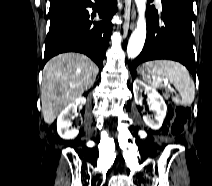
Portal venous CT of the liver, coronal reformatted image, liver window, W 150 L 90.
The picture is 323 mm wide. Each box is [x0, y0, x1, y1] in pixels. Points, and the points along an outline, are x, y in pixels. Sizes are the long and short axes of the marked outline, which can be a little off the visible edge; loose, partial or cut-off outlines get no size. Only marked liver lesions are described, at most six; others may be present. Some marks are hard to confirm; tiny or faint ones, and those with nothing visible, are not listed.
FINDINGS: This plane shows two marked liver lesions. (1) Hypoattenuating lesion, in the right liver lobe, at (56, 92). (2) Slightly hypoattenuating lesion in the right hepatic lobe, at (57, 108). Lesion 1 is hypoattenuating to the liver parenchyma by about 20 HU (90 versus 110 HU).
Conclusion: Two liver lesions in the right lobe on this plane.